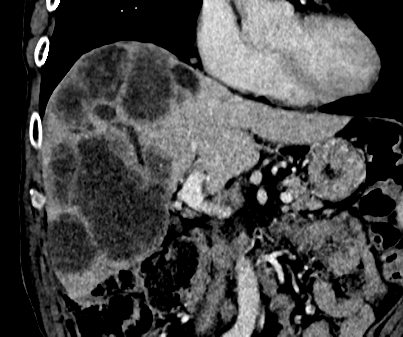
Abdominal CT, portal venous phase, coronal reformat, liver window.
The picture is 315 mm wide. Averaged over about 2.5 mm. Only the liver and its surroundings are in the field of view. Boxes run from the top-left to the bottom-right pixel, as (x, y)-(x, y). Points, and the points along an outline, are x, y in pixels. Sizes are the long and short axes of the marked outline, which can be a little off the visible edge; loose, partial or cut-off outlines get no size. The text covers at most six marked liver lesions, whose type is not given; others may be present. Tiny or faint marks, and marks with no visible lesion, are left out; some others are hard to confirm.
Description: One marked liver lesion appears as two separate parts on this plane. (1a) Large poorly enhancing, hypoattenuating part, in the right liver lobe, at (120, 192). (1b) Large hypoattenuating, poorly enhancing part, mostly in the right hepatic lobe, subcapsular, at (146, 85). Part 1a is hypoattenuating to the liver parenchyma by about 45 HU (35 versus 80 HU).